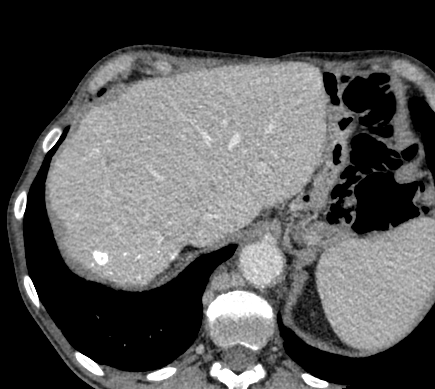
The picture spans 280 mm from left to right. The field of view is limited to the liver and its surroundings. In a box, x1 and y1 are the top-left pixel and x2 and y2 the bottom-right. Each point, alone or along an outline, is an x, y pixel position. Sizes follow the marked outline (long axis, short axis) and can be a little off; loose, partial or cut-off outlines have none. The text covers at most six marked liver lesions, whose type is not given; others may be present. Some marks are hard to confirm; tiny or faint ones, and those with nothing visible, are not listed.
Abdominal CT, portal venous phase, axial image, soft-tissue window, W 360 L 60.
FINDINGS: A markedly hyperattenuating lesion is seen in the right liver lobe; it measures about 11 by 9 mm on this slice. It contains markedly hyperattenuating material (over 500 HU) at (98, 255). Position: x1=94 y1=251 x2=110 y2=265.
Impression: Markedly hyperattenuating lesion in the right liver lobe, 1.1 cm on this slice.